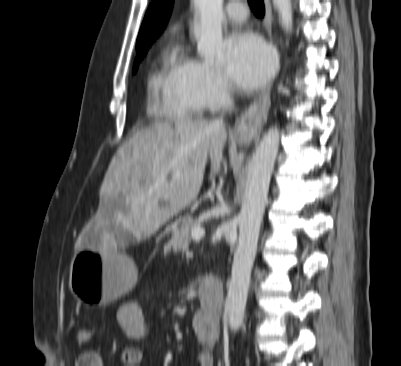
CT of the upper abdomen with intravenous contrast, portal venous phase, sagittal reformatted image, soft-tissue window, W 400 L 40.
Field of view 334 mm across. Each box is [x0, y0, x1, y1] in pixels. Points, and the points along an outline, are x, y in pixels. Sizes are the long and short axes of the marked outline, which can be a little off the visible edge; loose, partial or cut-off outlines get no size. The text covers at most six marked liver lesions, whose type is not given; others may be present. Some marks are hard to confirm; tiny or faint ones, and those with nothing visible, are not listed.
FINDINGS: At least four marked liver lesions are seen on this plane. (1) Hypoattenuating lesion, in the left hepatic lobe, abutting the liver capsule, at (114, 202). (2) 9 mm hypoattenuating lesion in the left liver lobe, within [158, 198, 168, 209]. (3) 10 x 6 mm hypoattenuating focal lesion in the left lobe, within [166, 171, 172, 182]. (4) Hypoattenuating lesion, in the left lobe, at (173, 125). Only its margin lies in this plane. Lesion 1 is hypoattenuating to the liver parenchyma by about 45 HU (30 versus 75 HU). It may consist of adjoining lesions.
Summary: Multiple liver lesions in the left lobe. All are hypoattenuating to the liver.